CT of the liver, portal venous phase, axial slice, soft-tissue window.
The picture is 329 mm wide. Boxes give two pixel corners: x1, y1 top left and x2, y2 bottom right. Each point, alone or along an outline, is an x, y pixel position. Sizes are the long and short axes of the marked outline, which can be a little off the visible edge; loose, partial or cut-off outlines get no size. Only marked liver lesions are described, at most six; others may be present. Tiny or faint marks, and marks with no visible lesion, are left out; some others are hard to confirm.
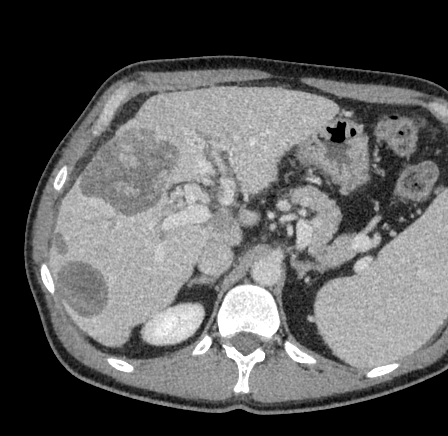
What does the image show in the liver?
This slice shows four marked areas, which belong to three liver lesions. (1a) 77 by 59 mm hypoattenuating part mostly in the right hepatic lobe, subcapsular, within x1=80 y1=128 x2=178 y2=214. (2) 44 by 34 mm hypoattenuating mass in the right lobe, posteriorly, within x1=56 y1=262 x2=107 y2=316. (1b) 18 by 16 mm round hypoattenuating part in the liver, within x1=212 y1=213 x2=235 y2=233. (3) 15 by 9 mm poorly enhancing, hypoattenuating lesion in the right liver lobe, within x1=54 y1=234 x2=67 y2=253.
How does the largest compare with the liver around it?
Part 1a measures about 50 HU against about 115 HU in the liver around it. It enhances only in part, measuring from about 25 to 95 HU. It is well defined.